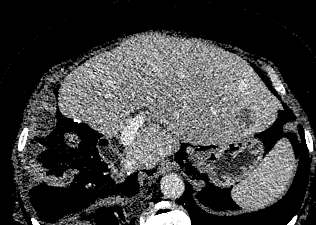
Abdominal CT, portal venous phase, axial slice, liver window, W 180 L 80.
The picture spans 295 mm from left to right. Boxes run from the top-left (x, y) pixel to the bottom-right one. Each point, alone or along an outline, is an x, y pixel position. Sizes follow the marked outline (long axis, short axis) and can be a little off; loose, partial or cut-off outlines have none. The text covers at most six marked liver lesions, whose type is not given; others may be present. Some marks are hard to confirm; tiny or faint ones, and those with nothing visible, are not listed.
Description: Rounded hypoattenuating lesion in the liver, about 2.2 x 2.0 cm. Its attenuation is about 65 HU; the adjacent liver is about 95 HU. Position: (234, 107) to (255, 128).
Summary: Rounded hypoattenuating lesion in the liver, 2.2 cm on this slice.